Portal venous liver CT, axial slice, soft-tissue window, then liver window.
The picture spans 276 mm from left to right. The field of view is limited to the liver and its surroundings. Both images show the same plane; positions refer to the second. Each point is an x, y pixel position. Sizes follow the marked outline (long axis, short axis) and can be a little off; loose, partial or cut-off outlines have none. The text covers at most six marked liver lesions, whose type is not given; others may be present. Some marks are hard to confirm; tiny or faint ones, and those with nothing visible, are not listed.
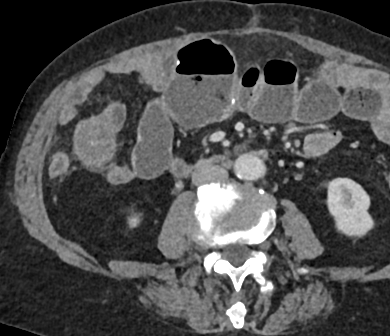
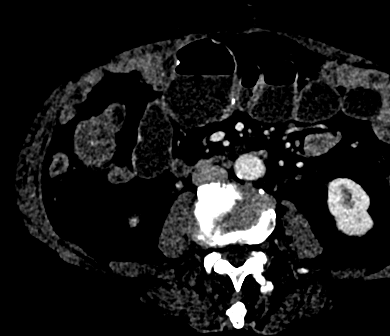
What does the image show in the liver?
A lesion is seen in the right lobe, subcapsular. This slice passes near its lower end.
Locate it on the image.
It lies at (92, 136).